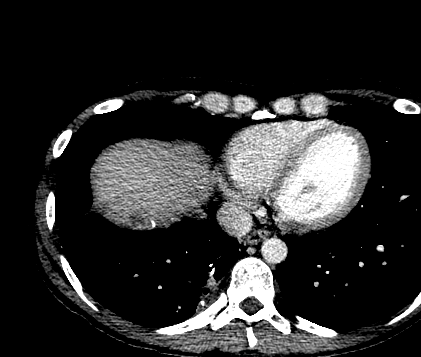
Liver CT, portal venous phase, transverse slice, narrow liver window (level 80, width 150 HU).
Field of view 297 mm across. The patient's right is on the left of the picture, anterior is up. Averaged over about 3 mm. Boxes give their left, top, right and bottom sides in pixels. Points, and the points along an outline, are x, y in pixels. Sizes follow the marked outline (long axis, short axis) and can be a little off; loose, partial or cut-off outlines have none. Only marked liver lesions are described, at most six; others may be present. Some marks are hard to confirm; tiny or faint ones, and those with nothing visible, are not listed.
- Findings: Hypoattenuating lesion in the liver.
- Position: It lies at (135, 219).
- Impression: Hypoattenuating lesion in the liver on this slice.